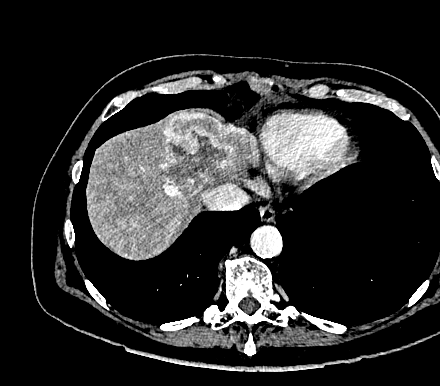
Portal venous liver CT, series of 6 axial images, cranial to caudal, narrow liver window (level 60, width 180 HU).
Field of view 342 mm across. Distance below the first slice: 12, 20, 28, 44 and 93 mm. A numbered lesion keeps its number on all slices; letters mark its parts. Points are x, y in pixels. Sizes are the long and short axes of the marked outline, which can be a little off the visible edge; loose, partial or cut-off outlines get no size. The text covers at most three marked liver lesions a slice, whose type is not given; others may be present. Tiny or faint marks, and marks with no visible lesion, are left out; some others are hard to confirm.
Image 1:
(1) This slice shows a large mass with heterogeneous enhancement in the liver. It is partially enhancing, ranging from about 35 to 110 HU. Position: (204, 155).
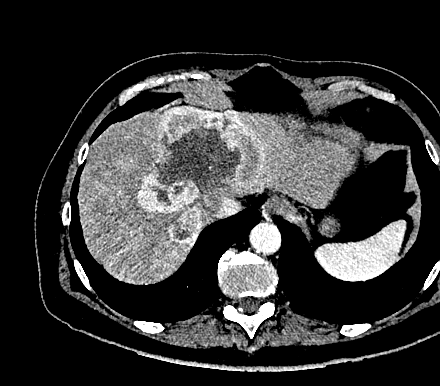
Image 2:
This slice shows two marked areas that join into one lesion outside it. (1a) Heterogeneously enhancing part, 100 x 86 mm, in the liver, at (202, 154). (1b) Heterogeneously enhancing part, 28 x 22 mm, mostly in the right hepatic lobe, subcapsular, at (185, 230). Part 1a enhances only in part, measuring from about 15 to 125 HU.
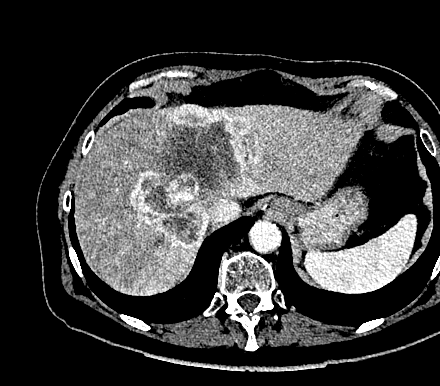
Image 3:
(1) There is a lobulated heterogeneously enhancing mass in the liver, measuring about 108 x 73 mm overall. It enhances only in part, measuring from about 20 to 125 HU. It may consist of adjoining lesions.
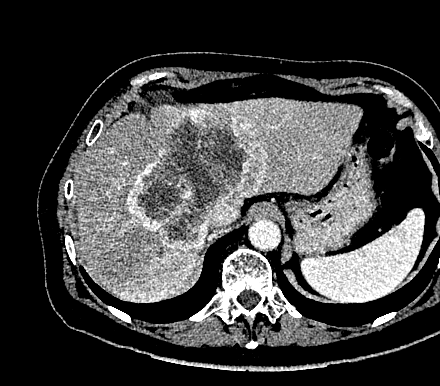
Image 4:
(1) This slice shows a large lobulated hypoattenuating mass in the liver. Its attenuation is about 40 HU; the adjacent liver is about 80 HU. It enhances only in part, measuring from about 10 to 105 HU. Position: (203, 163).
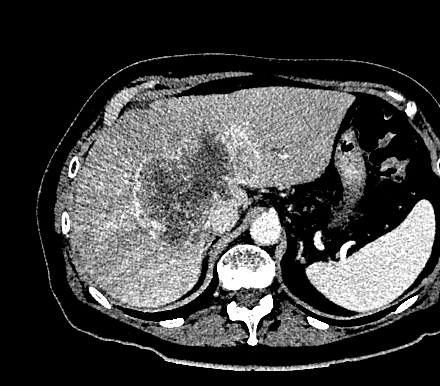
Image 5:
(1) A hypoattenuating mass is seen in the liver; it measures about 102 x 65 mm overall on this slice. It is hypoattenuating to the liver parenchyma by about 40 HU (45 versus 85 HU). It is partially enhancing, ranging from about 15 to 95 HU.
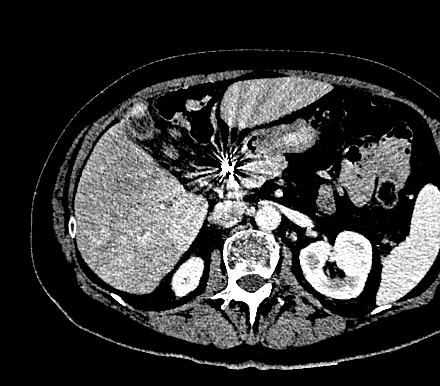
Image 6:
No focal liver lesion is marked on this slice.
Summary: Marked liver lesions in both lobes; areas that are separate on one slice join above or below it.